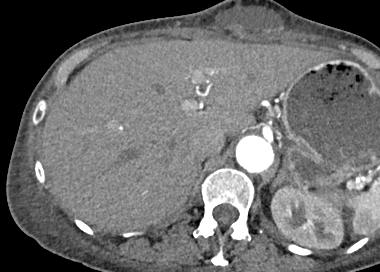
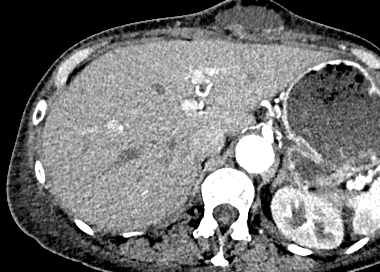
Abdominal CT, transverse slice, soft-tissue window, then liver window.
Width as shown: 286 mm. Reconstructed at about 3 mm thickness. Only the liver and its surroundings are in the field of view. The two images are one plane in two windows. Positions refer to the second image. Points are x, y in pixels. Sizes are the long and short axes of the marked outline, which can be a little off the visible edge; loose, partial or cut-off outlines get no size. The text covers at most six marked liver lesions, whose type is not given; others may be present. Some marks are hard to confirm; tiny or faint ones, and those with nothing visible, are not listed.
There is a hypoattenuating lesion in the liver. It is larger on the slices above. Position: (172, 143).